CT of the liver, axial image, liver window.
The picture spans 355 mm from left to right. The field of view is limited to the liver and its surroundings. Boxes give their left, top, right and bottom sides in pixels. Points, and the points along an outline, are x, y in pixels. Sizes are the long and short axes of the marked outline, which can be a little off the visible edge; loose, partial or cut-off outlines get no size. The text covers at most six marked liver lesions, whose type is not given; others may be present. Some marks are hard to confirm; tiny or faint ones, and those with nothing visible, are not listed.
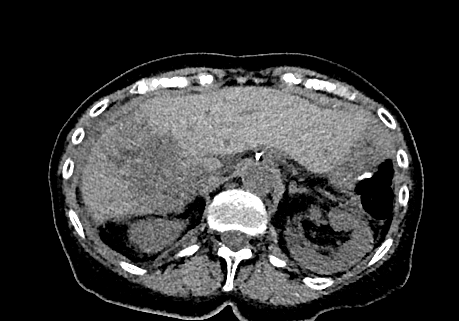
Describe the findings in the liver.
There is a large mass lesion mostly in the right hepatic lobe.
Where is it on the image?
Location on the image: (151, 163).